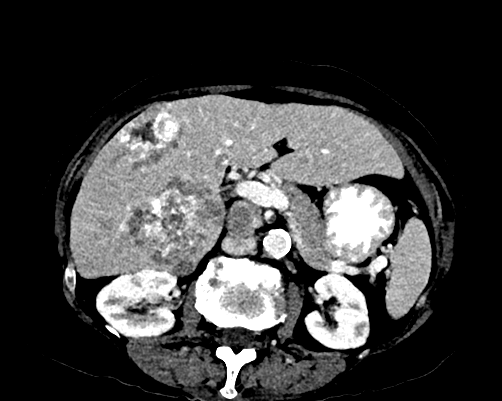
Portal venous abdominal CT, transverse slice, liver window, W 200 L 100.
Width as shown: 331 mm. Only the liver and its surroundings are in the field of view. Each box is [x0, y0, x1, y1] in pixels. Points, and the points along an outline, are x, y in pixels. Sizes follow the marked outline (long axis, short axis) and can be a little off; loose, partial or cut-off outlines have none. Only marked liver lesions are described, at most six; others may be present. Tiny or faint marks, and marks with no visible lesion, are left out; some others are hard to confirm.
This slice shows two marked areas that join into one lesion outside it. (1a) Part with heterogeneous contrast enhancement, 64 by 62 mm, in the liver, subcapsular, within [128, 178, 223, 274]. (1b) Part with heterogeneous contrast enhancement, 44 by 31 mm, in the liver, within [118, 108, 176, 167]. Part 1a ranges from about 75 to 170 HU.